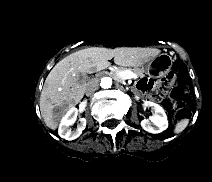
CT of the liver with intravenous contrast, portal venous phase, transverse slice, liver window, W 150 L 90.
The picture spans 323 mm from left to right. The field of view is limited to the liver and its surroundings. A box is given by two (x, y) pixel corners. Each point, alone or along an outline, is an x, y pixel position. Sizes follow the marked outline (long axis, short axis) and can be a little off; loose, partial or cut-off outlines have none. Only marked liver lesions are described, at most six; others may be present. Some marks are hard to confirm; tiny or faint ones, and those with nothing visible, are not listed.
Description: This slice shows at least two marked liver lesions. (1) 34 x 20 mm oval hypoattenuating lesion in the right hepatic lobe, within (52, 101)-(68, 120). (2) 16 x 12 mm hypoattenuating focal lesion in the right liver lobe, within (77, 73)-(84, 83). Lesion 1 measures about 85 HU against about 115 HU in the liver around it.
Summary: Multiple liver lesions in the right lobe, up to 3.4 cm here.